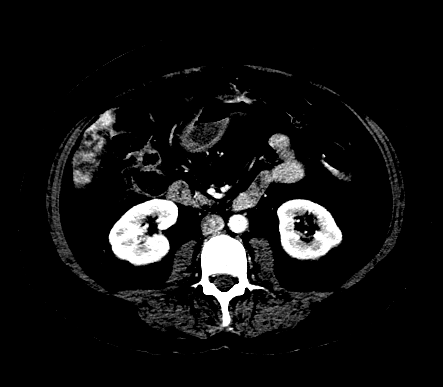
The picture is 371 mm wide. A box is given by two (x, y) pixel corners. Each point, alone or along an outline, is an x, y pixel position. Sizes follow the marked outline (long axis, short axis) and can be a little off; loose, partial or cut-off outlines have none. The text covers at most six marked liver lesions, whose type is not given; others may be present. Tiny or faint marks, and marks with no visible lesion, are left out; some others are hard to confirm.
Liver CT, axial image, liver window.
Findings: Lesion in the right liver lobe, abutting the liver capsule. This slice passes near its lower end. It is heterogeneous, ranging from about 20 to 95 HU. It lies at (88, 155).
Impression: Lesion in the right liver lobe.